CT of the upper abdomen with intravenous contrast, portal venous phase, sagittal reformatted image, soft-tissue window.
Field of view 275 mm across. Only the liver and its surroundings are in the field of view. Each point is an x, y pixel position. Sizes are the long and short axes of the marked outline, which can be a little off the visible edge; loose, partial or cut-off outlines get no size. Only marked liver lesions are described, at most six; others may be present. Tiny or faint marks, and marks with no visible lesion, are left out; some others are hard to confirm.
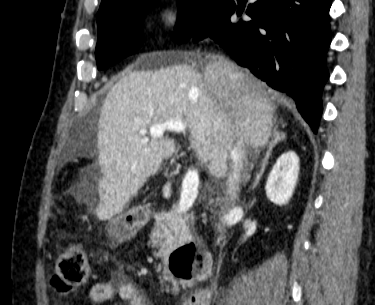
FINDINGS: Mass lesion with heterogeneous contrast enhancement in the liver, subcapsular. It could be a cluster of lesions or two adjacent lesions that have merged. It lies at (223, 81).
Conclusion: Mass lesion with heterogeneous contrast enhancement in the liver.